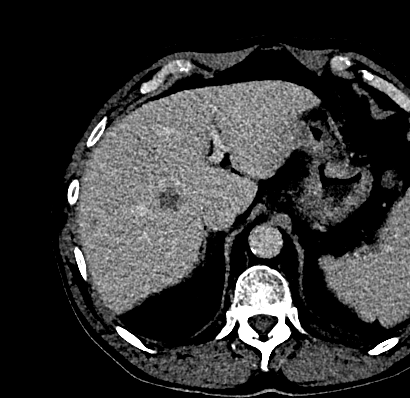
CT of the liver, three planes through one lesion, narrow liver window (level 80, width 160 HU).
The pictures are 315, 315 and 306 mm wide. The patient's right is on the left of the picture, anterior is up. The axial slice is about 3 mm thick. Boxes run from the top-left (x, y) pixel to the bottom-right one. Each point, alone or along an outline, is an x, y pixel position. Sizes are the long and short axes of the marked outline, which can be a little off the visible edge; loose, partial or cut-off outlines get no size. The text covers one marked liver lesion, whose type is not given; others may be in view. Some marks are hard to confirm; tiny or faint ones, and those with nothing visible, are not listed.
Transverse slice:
This slice shows a rounded hypoattenuating focal lesion in the right lobe, about 19 by 17 mm. It measures about 50 HU against about 90 HU in the liver around it. Its outline runs through 168,188 172,189 180,197 180,204 176,210 164,209 160,206 158,196 160,192.
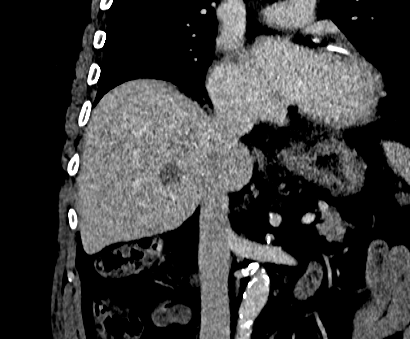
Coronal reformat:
20 by 18 mm. Outline: 166,162 173,162 178,166 180,170 180,181 176,185 163,185 159,180 158,174 160,169.
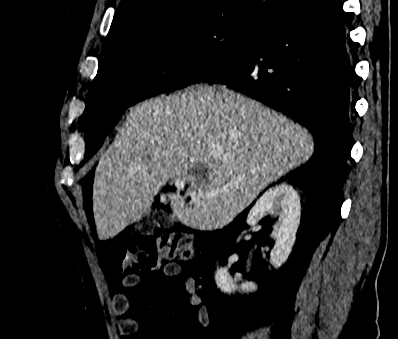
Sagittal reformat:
20 by 18 mm. Outline: 197,162 205,162 210,169 209,181 204,186 196,186 190,182 190,177 188,173 189,169.
Conclusion: The lesion spans 18 mm transverse, 18 mm anteroposterior and 19 mm craniocaudal, volume about 3.2 mL.